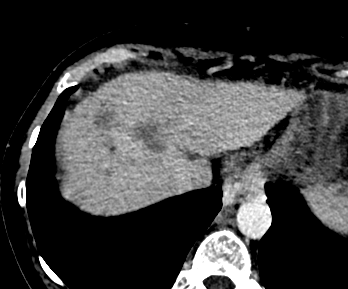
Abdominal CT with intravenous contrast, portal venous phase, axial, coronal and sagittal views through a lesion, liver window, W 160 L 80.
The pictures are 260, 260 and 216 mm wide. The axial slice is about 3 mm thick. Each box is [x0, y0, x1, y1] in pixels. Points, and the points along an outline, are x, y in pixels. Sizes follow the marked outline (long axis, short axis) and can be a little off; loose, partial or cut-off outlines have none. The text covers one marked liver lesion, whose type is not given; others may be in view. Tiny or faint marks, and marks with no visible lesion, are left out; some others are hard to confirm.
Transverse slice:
A hypoattenuating lesion is seen in the right liver lobe; it measures about 18 by 15 mm on this slice. Its attenuation is about 70 HU; the adjacent liver is about 95 HU. Outline: 103,106 107,106 110,108 114,116 112,125 107,129 100,128 95,123 95,116.
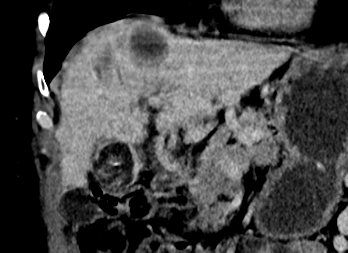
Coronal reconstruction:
21 by 14 mm. Its edge follows 103,52 109,53 112,59 113,69 109,77 102,79 98,77 95,66 98,57.
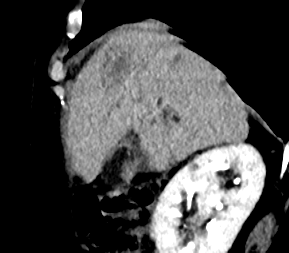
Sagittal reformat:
Location on the image: (117, 64).
Summary: Hypoattenuating lesion in the right liver lobe.